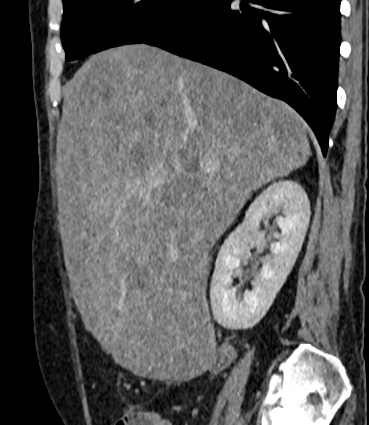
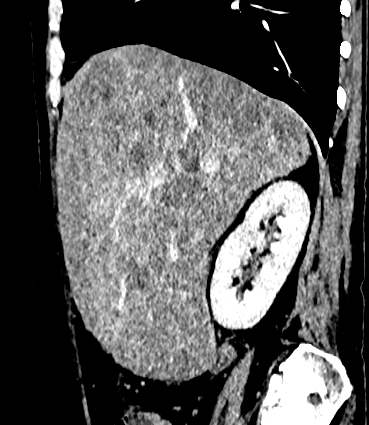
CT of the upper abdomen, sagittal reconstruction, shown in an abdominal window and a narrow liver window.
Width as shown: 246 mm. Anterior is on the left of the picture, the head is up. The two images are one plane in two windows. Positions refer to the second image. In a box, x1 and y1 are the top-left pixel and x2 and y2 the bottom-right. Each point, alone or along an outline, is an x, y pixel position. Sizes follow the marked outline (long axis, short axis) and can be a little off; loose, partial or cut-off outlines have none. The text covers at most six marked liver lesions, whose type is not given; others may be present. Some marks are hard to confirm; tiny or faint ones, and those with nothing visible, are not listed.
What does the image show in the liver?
There are at least five marked areas on this plane; they are parts of at least two liver lesions. (1a) Large slightly hypoattenuating part, in the liver, at (188, 195). (2a) Slightly hypoattenuating part in the liver, at (99, 84). (2b) Lobulated heterogeneous part, in the liver, at (148, 145). (1b) 2.2 x 1.6 cm ovoid hypoattenuating part in the liver, within x1=125 y1=260 x2=150 y2=288. (1c) 2.1 x 1.6 cm hypoattenuating part in the right hepatic lobe, toward the back, within x1=274 y1=112 x2=297 y2=141.
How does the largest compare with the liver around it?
Part 1a measures about 45 HU against about 60 HU in the liver around it. It could be a cluster of lesions or two adjacent lesions that have merged.